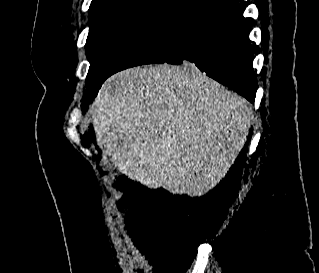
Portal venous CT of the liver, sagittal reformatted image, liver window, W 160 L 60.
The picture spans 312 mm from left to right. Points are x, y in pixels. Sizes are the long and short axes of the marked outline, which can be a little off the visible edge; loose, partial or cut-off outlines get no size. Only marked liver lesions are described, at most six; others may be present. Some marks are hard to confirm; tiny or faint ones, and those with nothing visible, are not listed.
{"findings": "This plane shows a faintly hypoattenuating lesion in the right liver lobe, anteriorly. Only its margin lies in this plane.", "appearance": "It measures about 55 HU against about 70 HU in the liver around it.", "position": "(111, 89).", "impression": "Faintly hypoattenuating lesion in the right liver lobe."}